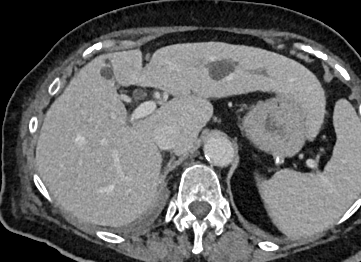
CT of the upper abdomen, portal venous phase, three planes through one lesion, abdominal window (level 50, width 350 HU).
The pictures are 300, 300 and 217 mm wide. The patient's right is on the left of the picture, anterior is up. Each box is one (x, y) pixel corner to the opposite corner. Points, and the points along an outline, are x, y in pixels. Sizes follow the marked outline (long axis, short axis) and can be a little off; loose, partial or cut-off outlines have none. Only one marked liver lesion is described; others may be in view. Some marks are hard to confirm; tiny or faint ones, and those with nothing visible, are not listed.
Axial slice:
A hypoattenuating focal lesion is seen in the left hepatic lobe; it measures about 22 by 16 mm on this slice. Its attenuation is about 10 HU; the adjacent liver is about 95 HU. It is well circumscribed. Position: (209, 60) to (233, 79).
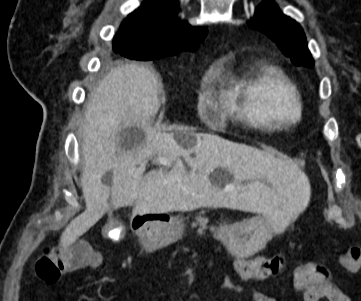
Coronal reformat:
21 by 20 mm. Location on the image: (209, 166) to (233, 189).
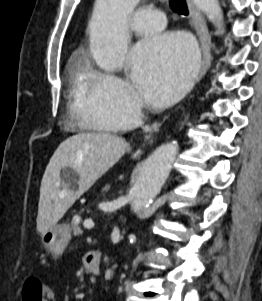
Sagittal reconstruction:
24 by 16 mm. Location on the image: (60, 166) to (79, 191).
Summary: The lesion spans 21 mm transverse, 17 mm anteroposterior and 21 mm craniocaudal, volume about 3.3 mL.